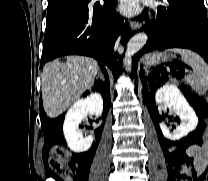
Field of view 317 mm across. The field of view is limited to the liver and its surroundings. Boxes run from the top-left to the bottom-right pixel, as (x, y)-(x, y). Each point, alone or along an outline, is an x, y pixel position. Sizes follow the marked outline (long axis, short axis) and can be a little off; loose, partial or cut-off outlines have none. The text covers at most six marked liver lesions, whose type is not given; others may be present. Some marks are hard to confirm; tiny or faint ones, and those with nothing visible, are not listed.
Portal venous CT of the liver, coronal reformat, liver window, W 150 L 80.
There is a round hypoattenuating focal lesion in the right lobe, measuring about 14 by 12 mm. Its attenuation is about 35 HU; the adjacent liver is about 90 HU. Location on the image: (59, 56)-(67, 63).